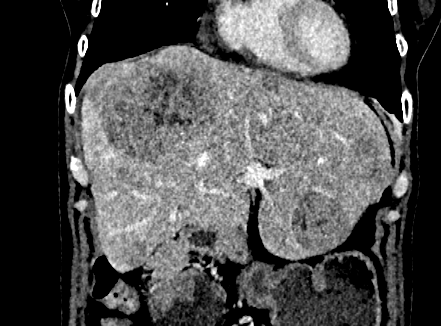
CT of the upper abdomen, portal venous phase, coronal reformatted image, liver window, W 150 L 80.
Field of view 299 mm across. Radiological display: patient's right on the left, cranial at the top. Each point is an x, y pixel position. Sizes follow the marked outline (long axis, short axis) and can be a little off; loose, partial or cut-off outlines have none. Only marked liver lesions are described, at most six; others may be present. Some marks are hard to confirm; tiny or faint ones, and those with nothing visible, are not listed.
This plane shows at least four marked liver lesions. (1) Hypoattenuating mass lesion, 88 x 65 mm, in the liver, at (142, 118). (2) 41 x 39 mm faintly hypoattenuating mass in the left lobe, at (318, 222). (3) Lobulated faintly hypoattenuating mass, in the left liver lobe, at (367, 148). (4) Faintly hypoattenuating focal lesion, 17 x 13 mm, in the right liver lobe, at (135, 255). Lesion 1 is hypoattenuating to the liver parenchyma by about 20 HU (75 versus 95 HU).